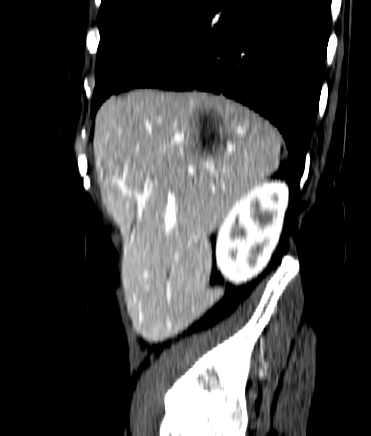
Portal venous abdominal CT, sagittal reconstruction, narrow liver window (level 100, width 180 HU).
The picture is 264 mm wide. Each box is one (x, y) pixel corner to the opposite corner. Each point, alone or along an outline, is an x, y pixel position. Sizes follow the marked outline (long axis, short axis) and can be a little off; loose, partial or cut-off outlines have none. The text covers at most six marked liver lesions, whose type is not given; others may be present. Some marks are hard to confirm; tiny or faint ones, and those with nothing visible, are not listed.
FINDINGS: Hypoattenuating mass in the right hepatic lobe. It is hypoattenuating to the liver parenchyma by about 45 HU (70 versus 115 HU). It enhances only in part, measuring from about 30 to 100 HU. It lies at (207, 136).
Summary: Hypoattenuating mass in the right hepatic lobe.